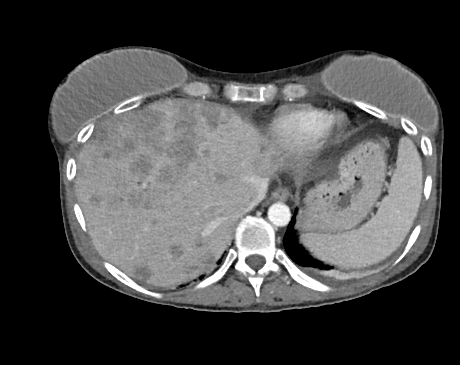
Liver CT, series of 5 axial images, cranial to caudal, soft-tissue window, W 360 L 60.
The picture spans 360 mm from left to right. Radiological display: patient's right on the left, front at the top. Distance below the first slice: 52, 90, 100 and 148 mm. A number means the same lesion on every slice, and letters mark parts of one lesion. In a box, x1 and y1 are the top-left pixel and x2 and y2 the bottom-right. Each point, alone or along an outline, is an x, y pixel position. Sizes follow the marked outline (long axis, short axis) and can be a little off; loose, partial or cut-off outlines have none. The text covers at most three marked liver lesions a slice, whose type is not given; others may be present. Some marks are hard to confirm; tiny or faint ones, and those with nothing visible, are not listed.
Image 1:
There are at least eight marked areas on this slice; they are parts of at least six liver lesions. (1a) Large hypoattenuating part mostly in the right hepatic lobe, at (152, 132). (1b) Lobulated faintly hypoattenuating part, in the right liver lobe, at (134, 199). (2) 1.5 x 1.4 cm rounded hypoattenuating lesion in the right hepatic lobe, posteriorly, within x1=133 y1=265 x2=150 y2=282. Part 1a is hypoattenuating to the liver parenchyma by about 20 HU (75 versus 95 HU). It could be a cluster of lesions or two adjacent lesions that have merged.
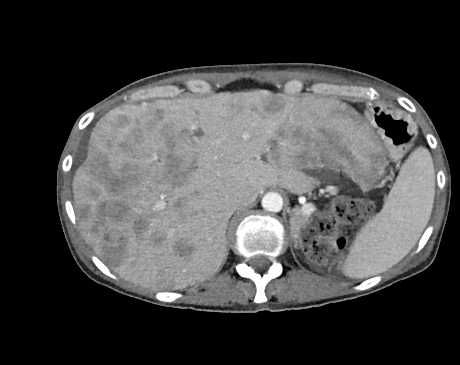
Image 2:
This slice shows at least six marked areas, which belong to at least five liver lesions. (1a) Large lobulated hypoattenuating part mostly in the right hepatic lobe, at (130, 160). (3) Large hypoattenuating lesion mostly in the left hepatic lobe, at (317, 146). (4) Hypoattenuating focal lesion, 1.8 x 1.6 cm, in the right hepatic lobe, posteriorly, within x1=173 y1=238 x2=195 y2=258. Part 1a's attenuation is about 85 HU; the adjacent liver is about 105 HU. It is heterogeneous, ranging from about 55 to 110 HU.
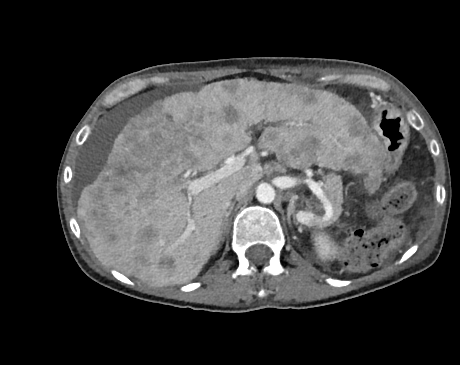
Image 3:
There are at least 11 marked areas on this slice; they are parts of at least six liver lesions. (1a) Large lobulated hypoattenuating part, mainly in the right lobe, at (156, 149). (3a) Hypoattenuating part, in the left liver lobe, at (367, 157). (3b) 2.8 x 2.2 cm hypoattenuating part mostly in the left hepatic lobe, within x1=288 y1=133 x2=320 y2=163. Part 1a measures about 80 HU against about 105 HU in the liver around it. Its outline is notched, as when neighboring lesions touch.
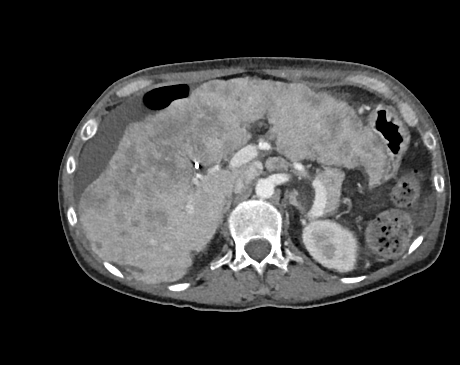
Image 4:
This slice shows at least five marked liver lesions. (1) Large lobulated hypoattenuating mass lesion mainly in the right lobe, at (157, 156). (3) Hypoattenuating lesion mainly in the left lobe, at (335, 122). It is larger on the slices above. (5) Round hypoattenuating lesion, 1.8 x 1.7 cm, in the left lobe, within x1=303 y1=86 x2=324 y2=107. Lesion 1's attenuation is about 80 HU; the adjacent liver is about 105 HU. It could be a cluster of lesions or two adjacent lesions that have merged.
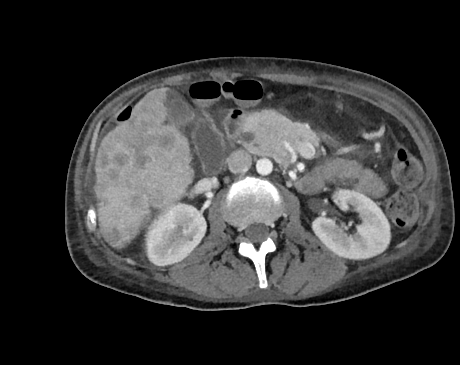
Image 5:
At least two marked liver lesions are seen on this slice. (1) Large slightly hypoattenuating lesion, in the right liver lobe, at (141, 136). It is larger on the slices above. (6) Rounded hypoattenuating lesion, 1.2 x 1.2 cm, in the right hepatic lobe, toward the back, within x1=106 y1=228 x2=120 y2=242. Lesion 1's attenuation is about 85 HU; the adjacent liver is about 100 HU. It could be a cluster of lesions or two adjacent lesions that have merged.
Summary: More than 15 liver lesions are marked in the scan in both lobes.